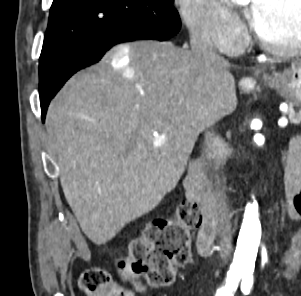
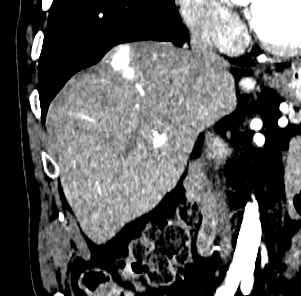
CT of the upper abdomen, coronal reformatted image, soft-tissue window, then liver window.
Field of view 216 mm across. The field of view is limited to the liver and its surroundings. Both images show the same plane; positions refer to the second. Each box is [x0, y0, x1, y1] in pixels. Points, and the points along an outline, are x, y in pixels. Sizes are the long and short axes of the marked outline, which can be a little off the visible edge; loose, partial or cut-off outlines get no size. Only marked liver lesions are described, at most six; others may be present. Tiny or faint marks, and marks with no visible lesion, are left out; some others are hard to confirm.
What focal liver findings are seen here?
There is a hyperattenuating focal lesion in the right lobe, subcapsular, measuring about 26 by 13 mm overall.
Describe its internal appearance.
It measures about 200 HU against about 70 HU in the liver around it. It could be a cluster of lesions or two adjacent lesions that have merged.
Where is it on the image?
It lies within [112, 44, 133, 78].